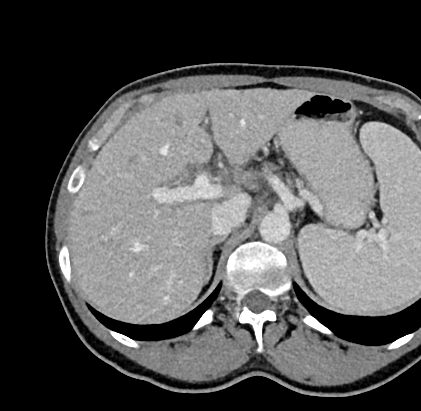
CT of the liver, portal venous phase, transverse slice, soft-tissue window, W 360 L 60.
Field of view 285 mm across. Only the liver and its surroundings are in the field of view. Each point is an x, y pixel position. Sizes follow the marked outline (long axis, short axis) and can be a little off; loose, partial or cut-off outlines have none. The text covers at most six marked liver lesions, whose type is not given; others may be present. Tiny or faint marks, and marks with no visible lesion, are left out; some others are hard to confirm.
- Findings: This slice shows a hypoattenuating lesion in the right liver lobe.
- Position: (131, 159).
- Impression: Hypoattenuating lesion in the right liver lobe on this slice.